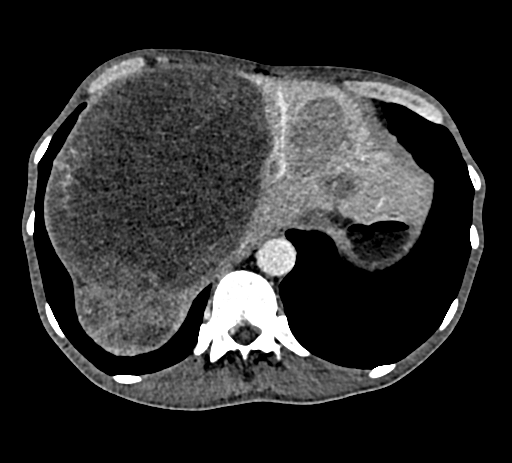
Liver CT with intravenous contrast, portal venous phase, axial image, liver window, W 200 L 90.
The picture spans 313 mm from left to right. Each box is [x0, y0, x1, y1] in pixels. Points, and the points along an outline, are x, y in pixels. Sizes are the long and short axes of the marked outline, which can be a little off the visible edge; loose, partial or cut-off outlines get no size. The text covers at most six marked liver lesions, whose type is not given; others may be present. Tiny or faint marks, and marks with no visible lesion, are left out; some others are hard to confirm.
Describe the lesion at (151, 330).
Hypoattenuating lesion in the right hepatic lobe, toward the back.
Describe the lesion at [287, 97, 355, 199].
Lobulated hypoattenuating lesion in the left liver lobe, about 6.4 x 4.0 cm overall. Its attenuation is about 85 HU; the adjacent liver is about 110 HU. Its outline is notched, as when neighboring lesions touch.
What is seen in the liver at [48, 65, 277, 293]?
Hypoattenuating, poorly enhancing mass in the liver, abutting the liver capsule, about 15.8 x 12.3 cm. Its attenuation is about 35 HU; the adjacent liver is about 95 HU.